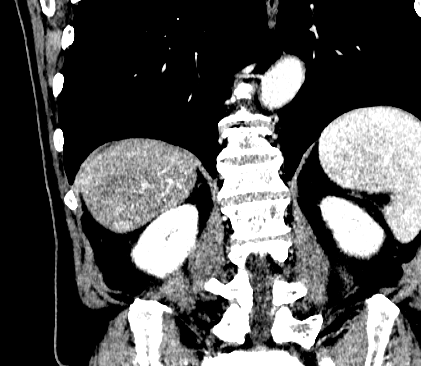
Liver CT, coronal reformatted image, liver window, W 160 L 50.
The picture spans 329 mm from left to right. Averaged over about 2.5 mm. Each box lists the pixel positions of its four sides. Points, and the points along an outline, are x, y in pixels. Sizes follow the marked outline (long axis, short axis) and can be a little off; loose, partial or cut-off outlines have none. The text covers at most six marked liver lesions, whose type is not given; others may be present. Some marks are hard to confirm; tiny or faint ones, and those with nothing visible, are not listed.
This plane shows an ovoid hyperattenuating lesion in the right lobe, about 11 by 6 mm. Its attenuation is about 95 HU; the adjacent liver is about 70 HU. Position: left=113, top=221, right=126, bottom=227.